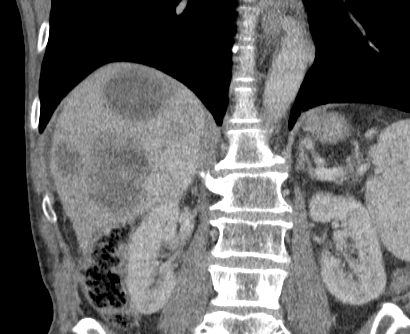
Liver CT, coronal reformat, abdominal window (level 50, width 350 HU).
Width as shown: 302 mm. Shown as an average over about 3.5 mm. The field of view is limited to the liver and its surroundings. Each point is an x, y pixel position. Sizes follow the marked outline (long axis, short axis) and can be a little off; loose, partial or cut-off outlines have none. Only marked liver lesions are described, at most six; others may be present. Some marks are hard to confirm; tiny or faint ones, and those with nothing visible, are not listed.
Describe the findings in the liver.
One marked liver lesion appears as three separate parts on this plane. (1a) 6.0 x 4.7 cm hypoattenuating part in the right hepatic lobe, at (117, 175). (1b) Oval hypoattenuating part, 5.3 x 4.0 cm, in the right liver lobe, at (137, 94). (1c) Hypoattenuating part, 2.5 x 1.9 cm, in the right liver lobe, at (68, 161).
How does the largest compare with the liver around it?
Part 1a's attenuation is about 40 HU; the adjacent liver is about 80 HU.